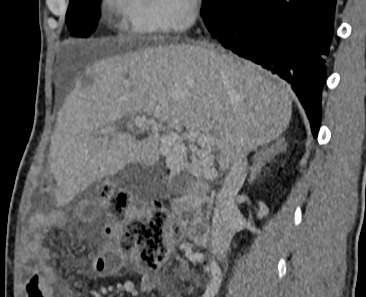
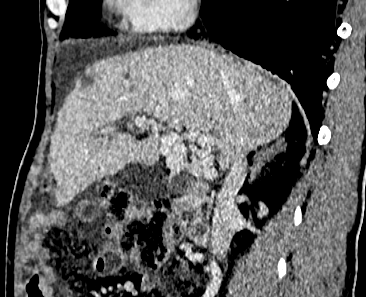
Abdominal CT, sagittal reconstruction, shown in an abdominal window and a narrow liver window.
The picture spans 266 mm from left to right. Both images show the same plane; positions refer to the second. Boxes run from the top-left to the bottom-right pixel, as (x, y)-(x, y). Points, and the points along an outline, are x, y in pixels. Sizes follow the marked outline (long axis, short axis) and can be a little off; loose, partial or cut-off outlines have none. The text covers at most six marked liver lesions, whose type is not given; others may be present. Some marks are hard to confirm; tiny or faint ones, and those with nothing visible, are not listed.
FINDINGS: Two focal liver lesions are marked on this plane. (1) Round hypoattenuating lesion, 1.2 x 1.1 cm, in the left liver lobe, outline (82, 73) (90, 74) (93, 77) (91, 86) (81, 86) (79, 77). (2) Hypoattenuating lesion, 0.4 cm, in the liver, within (124, 73)-(128, 77). At this size, lesion 2 is too small to characterize. Lesion 1 measures about 30 HU against about 75 HU in the liver around it.
IMPRESSION: Two liver lesions, the largest 1.2 cm on this plane.